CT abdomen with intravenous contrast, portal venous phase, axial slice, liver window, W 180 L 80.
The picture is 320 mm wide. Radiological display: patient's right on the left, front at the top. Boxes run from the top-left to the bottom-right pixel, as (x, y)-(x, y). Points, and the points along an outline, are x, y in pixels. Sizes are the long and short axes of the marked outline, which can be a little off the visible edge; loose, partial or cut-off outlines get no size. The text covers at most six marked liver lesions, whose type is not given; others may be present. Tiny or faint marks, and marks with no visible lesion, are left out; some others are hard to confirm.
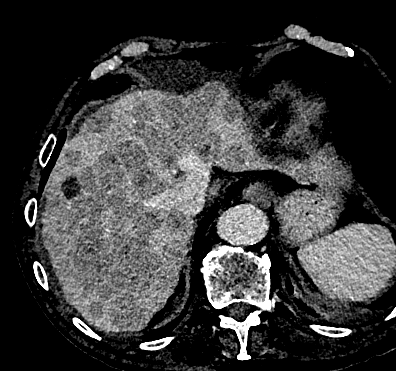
- Findings: One marked liver lesion appears as at least seven separate parts on this slice. (1a) Large hypoattenuating part mainly in the right lobe, at (119, 269). (1b) Lobulated hypoattenuating part mainly in the left lobe, 4.0 x 2.1 cm overall, within (198, 135)-(245, 166). (1c) Mildly hypoattenuating part, in the left hepatic lobe, at (212, 93). (1d) 2.4 x 1.8 cm oval hypoattenuating part in the right hepatic lobe, anteriorly, within (85, 106)-(111, 132). (1e) 1.9 x 1.7 cm round hypoattenuating part in the right lobe, within (61, 177)-(80, 199). (1f) 1.1 x 0.9 cm hypoattenuating part in the right lobe, within (65, 152)-(77, 163).
- Appearance: Part 1a measures about 70 HU against about 90 HU in the liver around it. It could be a cluster of lesions or two adjacent lesions that have merged.